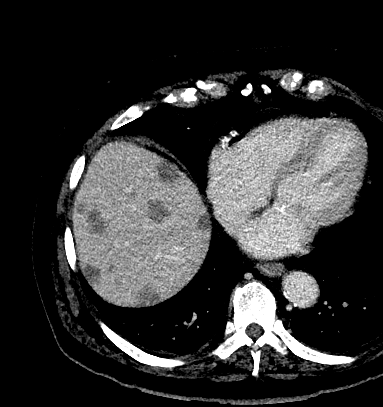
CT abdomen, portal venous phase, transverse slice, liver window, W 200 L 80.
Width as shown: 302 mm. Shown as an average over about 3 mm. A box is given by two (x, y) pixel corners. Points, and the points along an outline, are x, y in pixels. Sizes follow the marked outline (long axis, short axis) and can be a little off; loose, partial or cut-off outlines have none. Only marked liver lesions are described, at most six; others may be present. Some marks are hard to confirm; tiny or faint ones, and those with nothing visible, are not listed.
Description: This slice shows six marked areas, which belong to three liver lesions. (1a) Lobulated hypoattenuating part, in the right liver lobe, at (97, 223). It is larger on the slices above. (1b) Poorly enhancing, hypoattenuating part, in the liver, at (167, 174). It is larger on the slices above. (1c) Hypoattenuating part in the right liver lobe, at (157, 211). It is larger on the slices above. (2a) Hypoattenuating part, in the right hepatic lobe, posteriorly, abutting the liver capsule, at (148, 296). This slice passes near its upper end. (2b) Hypoattenuating, poorly enhancing part, in the right lobe, toward the back, subcapsular, at (92, 274). It is larger on the slices below. (3) 11 x 9 mm rounded poorly enhancing, hypoattenuating focal lesion in the liver, outline (201, 216) (205, 216) (208, 220) (208, 226) (206, 228) (201, 228) (198, 226) (198, 220). Part 1a's attenuation is about 65 HU; the adjacent liver is about 100 HU. It could be a cluster of lesions or two adjacent lesions that have merged.
Impression: Multiple liver lesions. All are hypoattenuating to the liver.